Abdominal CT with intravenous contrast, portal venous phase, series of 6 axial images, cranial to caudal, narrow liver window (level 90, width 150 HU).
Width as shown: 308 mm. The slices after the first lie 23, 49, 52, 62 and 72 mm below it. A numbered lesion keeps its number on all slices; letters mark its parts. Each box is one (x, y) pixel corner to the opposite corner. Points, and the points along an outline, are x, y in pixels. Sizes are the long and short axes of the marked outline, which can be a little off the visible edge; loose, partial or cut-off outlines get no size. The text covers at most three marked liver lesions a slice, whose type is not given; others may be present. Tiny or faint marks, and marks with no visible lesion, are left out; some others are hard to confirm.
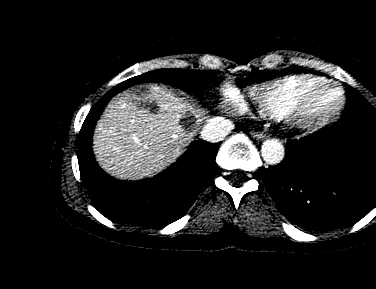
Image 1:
Two focal liver lesions are marked on this slice. (1) Rounded hypoattenuating, poorly enhancing lesion, 1.7 x 1.6 cm, in the liver, within (179, 112) to (198, 132). (2) Poorly enhancing, hypoattenuating lesion, in the right hepatic lobe, anteriorly, at (151, 106). Lesion 1's attenuation is about 55 HU; the adjacent liver is about 115 HU.
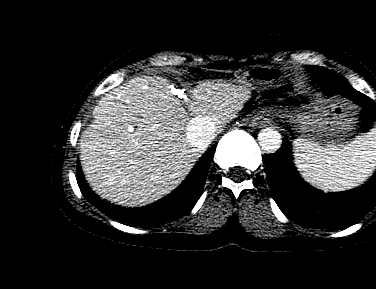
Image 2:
(3) This slice shows a hypoattenuating lesion in the right lobe. Location on the image: (87, 118).
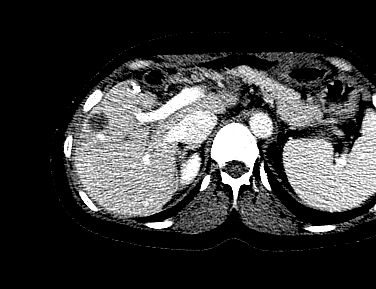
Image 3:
Two marked liver lesions are seen on this slice. (4) Rounded hypoattenuating, poorly enhancing focal lesion, 1.7 x 1.6 cm, in the right liver lobe, within (88, 113) to (108, 132). (5) 0.4 cm hypoattenuating lesion in the right liver lobe, within (124, 136) to (128, 140). Lesion 5 is too small to characterize. Lesion 4's attenuation is about 55 HU; the adjacent liver is about 115 HU. It is well circumscribed.
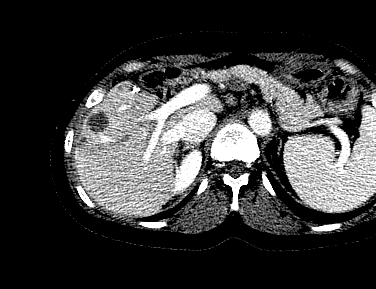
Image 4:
(4) Round poorly enhancing, hypoattenuating lesion in the right lobe, about 1.8 x 1.7 cm. It measures about 50 HU against about 115 HU in the liver around it. Its margin is well defined. Location on the image: (87, 112) to (108, 132).
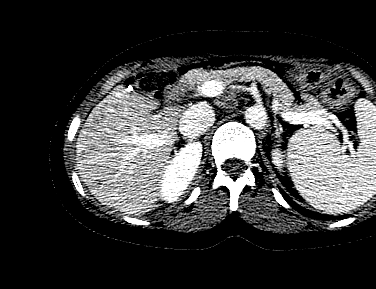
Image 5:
(6) This slice shows a hypoattenuating lesion in the right hepatic lobe, posteriorly, about 0.3 cm. It is too small to characterize. It lies within (98, 181) to (100, 184).
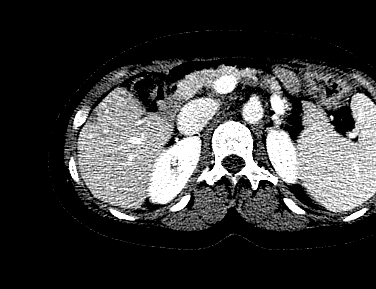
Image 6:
(7) Hypoattenuating lesion in the right liver lobe. Location on the image: (94, 116).
IMPRESSION: Seven marked liver lesions are seen on these slices. The largest by volume spans 18 mm transverse, 17 mm anteroposterior and 16 mm craniocaudal, volume about 2.9 mL.